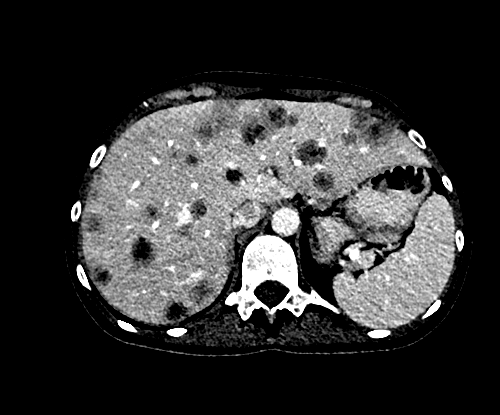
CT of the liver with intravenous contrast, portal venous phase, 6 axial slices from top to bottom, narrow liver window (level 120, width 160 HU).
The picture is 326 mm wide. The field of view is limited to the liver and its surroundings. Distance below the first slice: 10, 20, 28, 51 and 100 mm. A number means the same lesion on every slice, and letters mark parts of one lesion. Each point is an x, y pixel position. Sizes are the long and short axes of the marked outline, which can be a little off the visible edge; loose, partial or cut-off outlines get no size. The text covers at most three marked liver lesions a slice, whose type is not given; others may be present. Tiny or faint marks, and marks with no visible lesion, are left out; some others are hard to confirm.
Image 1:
This slice shows 14 marked areas, which belong to 12 liver lesions. (1a) Hypoattenuating part, mostly in the left hepatic lobe, at (266, 118). This slice passes near its upper end. (2) 3.4 x 2.2 cm ovoid hypoattenuating mass lesion in the left hepatic lobe, at (374, 132). (3) 1.9 x 1.6 cm hypoattenuating lesion in the left liver lobe, at (309, 153). Part 1a's attenuation is about 100 HU; the adjacent liver is about 145 HU. It shows heterogeneous contrast enhancement, from about 50 to 135 HU.
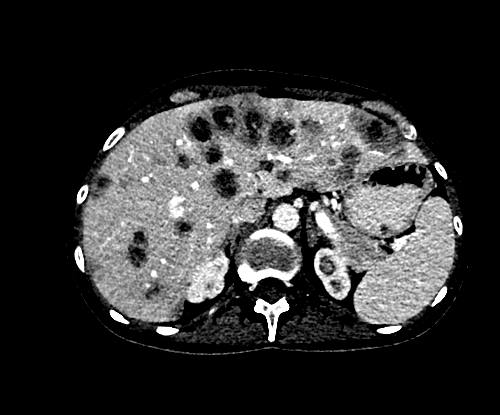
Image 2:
This slice shows 13 marked areas, which belong to seven liver lesions. (1a) Large lobulated hypoattenuating part mostly in the left hepatic lobe, at (253, 122). (2) 4.3 x 2.1 cm hypoattenuating lesion in the left lobe, at (375, 135). (1b) 2.6 x 1.4 cm hypoattenuating part in the liver, at (350, 156). Part 1a's attenuation is about 80 HU; the adjacent liver is about 145 HU. It enhances only in part.
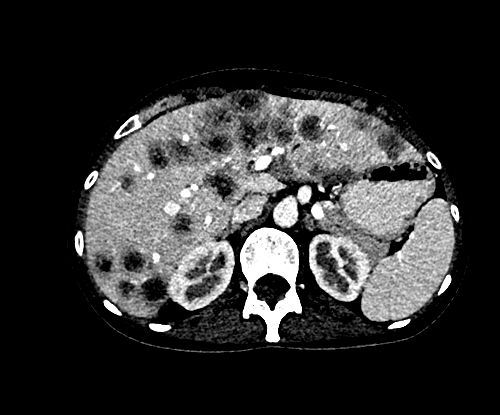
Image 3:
There are seven marked areas on this slice; they are parts of six liver lesions. (1a) Large hypoattenuating part, in the liver, at (249, 119). (4) Hypoattenuating mass lesion in the right lobe, posteriorly, 3.9 x 2.5 cm overall, at (154, 288). (2) Lobulated hypoattenuating mass in the left lobe, 4.0 x 1.5 cm overall, at (389, 144). Part 1a's attenuation is about 95 HU; the adjacent liver is about 145 HU. It enhances unevenly, from about 50 to 140 HU.
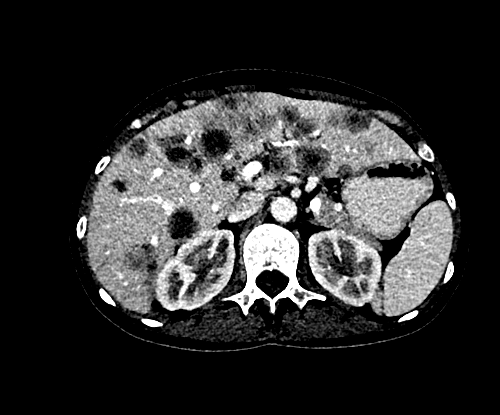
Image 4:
This slice shows nine marked areas, which belong to six liver lesions. (1a) Large hypoattenuating part, in the liver, at (279, 125). (5) 2.2 x 2.0 cm round hypoattenuating, poorly enhancing lesion in the right lobe, at (183, 226). (2a) Hypoattenuating part, 2.9 x 1.6 cm, in the left lobe, at (355, 121). Part 1a's attenuation is about 100 HU; the adjacent liver is about 140 HU. It enhances only in part, measuring from about 35 to 155 HU.
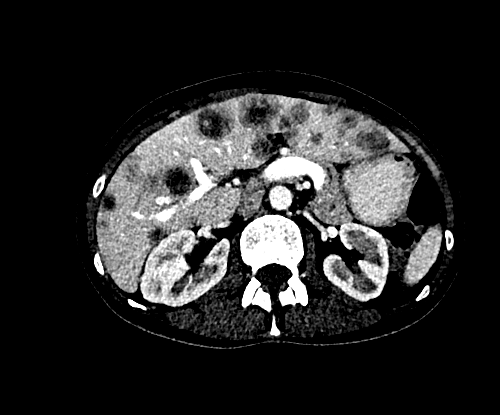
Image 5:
There are at least seven marked areas on this slice; they are parts of at least six liver lesions. (1a) Lobulated hypoattenuating part, in the liver, at (267, 116). (2) Hypoattenuating lesion, 3.8 x 1.8 cm, mostly in the left hepatic lobe, at (372, 143). (6) Lobulated hypoattenuating mass in the right lobe, at (178, 181). Part 1a is hypoattenuating to the liver parenchyma by about 50 HU (95 versus 145 HU). It enhances unevenly, from about 45 to 140 HU.
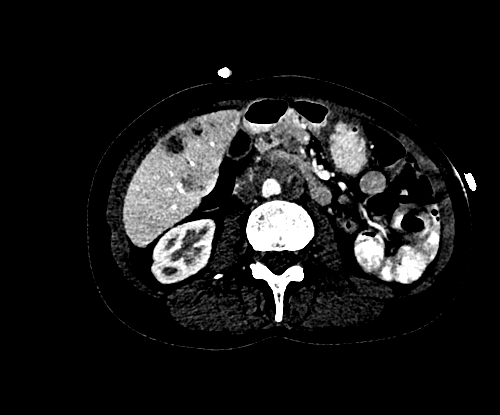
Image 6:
Three focal liver lesions are marked on this slice. (7) 1.5 x 1.4 cm round hypoattenuating, poorly enhancing lesion in the right hepatic lobe, anteriorly, at (174, 143). (6) Hypoattenuating focal lesion, in the right lobe, at (189, 183). It is larger on the slices above. (8) 0.7 cm hypoattenuating lesion in the liver, at (197, 130). At this size, lesion 8 is too small to characterize. Lesion 7's attenuation is about 55 HU; the adjacent liver is about 145 HU.
IMPRESSION: More than 15 liver lesions are marked in the scan in both lobes.